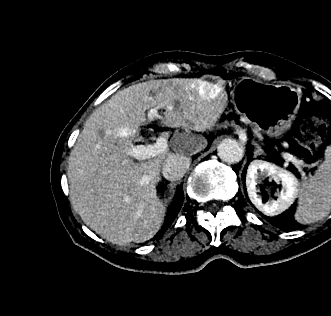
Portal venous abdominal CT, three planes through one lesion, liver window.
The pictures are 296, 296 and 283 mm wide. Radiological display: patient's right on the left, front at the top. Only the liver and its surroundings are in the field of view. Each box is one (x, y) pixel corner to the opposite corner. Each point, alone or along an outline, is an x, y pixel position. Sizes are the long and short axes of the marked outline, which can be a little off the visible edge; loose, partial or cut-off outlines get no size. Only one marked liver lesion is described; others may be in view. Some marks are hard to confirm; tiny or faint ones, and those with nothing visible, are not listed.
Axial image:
Ovoid hypoattenuating lesion in the left lobe, subcapsular, about 1.2 x 0.7 cm. It is hypoattenuating to the liver parenchyma by about 45 HU (60 versus 105 HU). Its outline runs through 205,76 213,76 217,79 217,82 213,83 206,81.
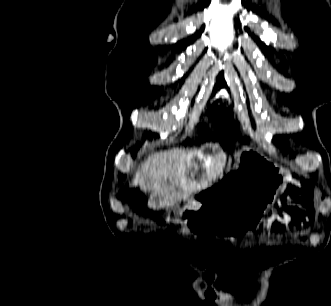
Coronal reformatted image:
Location on the image: (210, 148).
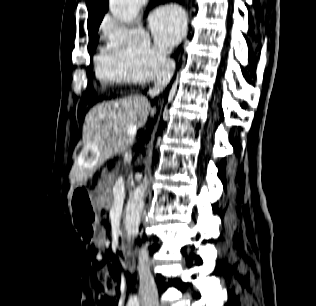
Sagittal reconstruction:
Position: (80, 144).
Summary: Ovoid hypoattenuating lesion in the left lobe.